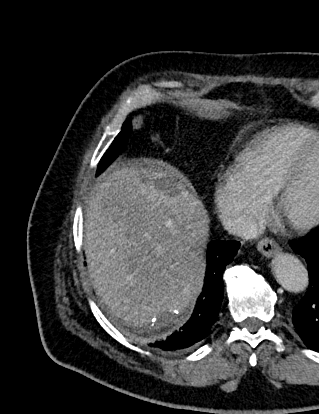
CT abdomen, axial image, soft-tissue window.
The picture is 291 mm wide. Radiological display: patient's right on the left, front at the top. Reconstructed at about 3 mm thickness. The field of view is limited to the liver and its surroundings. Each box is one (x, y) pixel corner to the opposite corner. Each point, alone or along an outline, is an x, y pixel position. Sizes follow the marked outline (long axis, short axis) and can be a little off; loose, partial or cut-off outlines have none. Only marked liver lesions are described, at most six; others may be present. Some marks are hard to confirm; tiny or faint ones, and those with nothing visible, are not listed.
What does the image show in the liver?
This slice shows a hypoattenuating mass mostly in the right hepatic lobe. It is larger on the slices below.
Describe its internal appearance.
It measures about 35 HU against about 70 HU in the liver around it.
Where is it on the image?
Position: (169, 185).